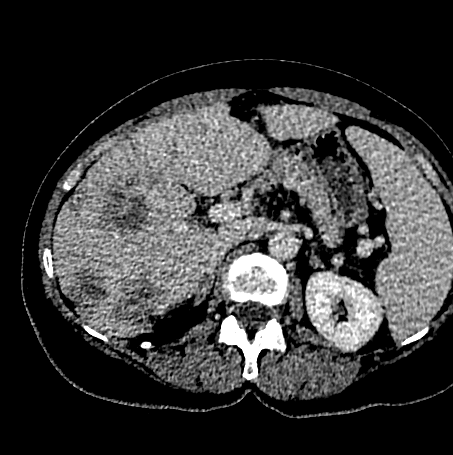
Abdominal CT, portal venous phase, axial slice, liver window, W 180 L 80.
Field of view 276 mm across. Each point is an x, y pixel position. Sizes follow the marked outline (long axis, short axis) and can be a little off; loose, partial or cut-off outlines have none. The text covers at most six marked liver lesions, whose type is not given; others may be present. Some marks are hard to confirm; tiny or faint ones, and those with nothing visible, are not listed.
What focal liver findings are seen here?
One marked liver lesion appears as four separate parts on this slice. (1a) 3.4 x 3.1 cm hypoattenuating, poorly enhancing part in the right hepatic lobe, at (128, 213). (1b) 3.5 x 2.9 cm hypoattenuating part in the right lobe, at (136, 303). (1c) Round hypoattenuating part, 2.6 x 2.6 cm, in the right hepatic lobe, subcapsular, at (87, 287). (1d) Hypoattenuating part in the right hepatic lobe, at (80, 199).
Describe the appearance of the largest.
Part 1a's attenuation is about 55 HU; the adjacent liver is about 90 HU.